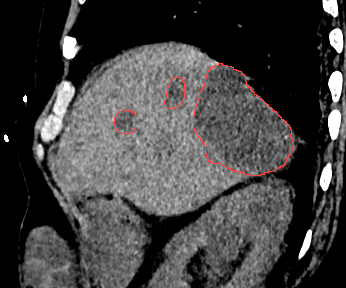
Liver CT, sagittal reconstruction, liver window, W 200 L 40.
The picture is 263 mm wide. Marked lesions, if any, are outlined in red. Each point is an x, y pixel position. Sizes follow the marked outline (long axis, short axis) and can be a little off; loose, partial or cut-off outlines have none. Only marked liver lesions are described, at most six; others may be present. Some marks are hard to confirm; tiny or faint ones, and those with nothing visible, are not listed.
Description: This plane shows three marked liver lesions. (1) 91 x 62 mm oval lesion in the right liver lobe, at (240, 131). (2) 24 x 13 mm lesion in the right lobe, at (175, 94). (3) 18 x 17 mm rounded focal lesion in the liver, at (125, 121).
IMPRESSION: Multiple liver lesions, up to 9.1 cm here.